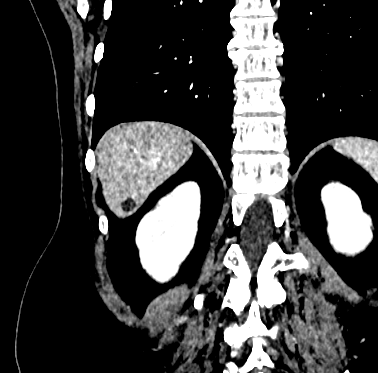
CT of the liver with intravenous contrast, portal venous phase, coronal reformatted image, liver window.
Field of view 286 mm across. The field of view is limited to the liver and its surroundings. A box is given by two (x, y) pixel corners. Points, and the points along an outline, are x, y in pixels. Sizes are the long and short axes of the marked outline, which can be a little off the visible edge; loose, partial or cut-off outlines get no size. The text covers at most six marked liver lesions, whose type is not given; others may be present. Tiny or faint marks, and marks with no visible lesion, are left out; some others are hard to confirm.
{"findings": "Hypoattenuating lesion in the right lobe, about 1.1 x 1.0 cm.", "appearance": "Its attenuation is about 10 HU; the adjacent liver is about 100 HU. It is well circumscribed.", "position": "(121, 198)-(135, 211).", "impression": "Hypoattenuating lesion, 1.1 cm, in the right lobe."}